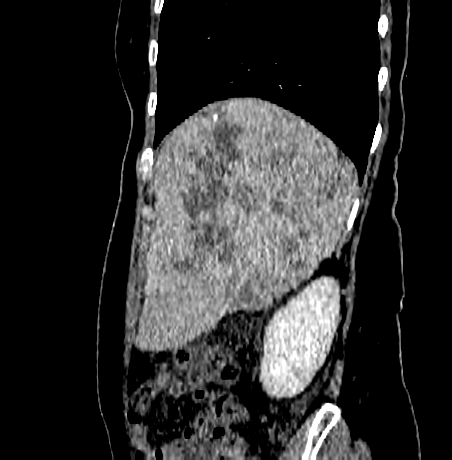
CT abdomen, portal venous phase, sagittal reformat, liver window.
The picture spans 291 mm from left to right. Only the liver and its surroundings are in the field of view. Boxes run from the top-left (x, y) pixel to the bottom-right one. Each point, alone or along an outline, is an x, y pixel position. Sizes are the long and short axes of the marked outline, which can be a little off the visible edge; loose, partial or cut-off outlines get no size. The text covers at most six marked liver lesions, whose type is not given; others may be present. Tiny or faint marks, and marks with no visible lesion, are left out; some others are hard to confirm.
- Findings: This plane shows at least four marked areas, which belong to at least three liver lesions. (1) Large hypoattenuating mass, in the right hepatic lobe, at (211, 186). (2a) Mildly hypoattenuating part, in the right hepatic lobe, at (249, 292). (2b) Hypoattenuating part, in the right hepatic lobe, at (291, 246). (3) 10 x 8 mm rounded hypoattenuating, poorly enhancing lesion in the right lobe, outline 271,202 281,202 283,205 281,213 275,213 274,210 271,210.
- Appearance: Lesion 1 measures about 60 HU against about 90 HU in the liver around it. It is partially enhancing, ranging from about 30 to 100 HU. Its outline is notched, as when neighboring lesions touch.
- Impression: Multiple liver lesions in the right lobe. All are hypoattenuating to the liver.